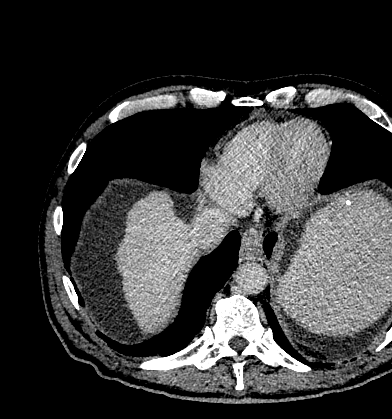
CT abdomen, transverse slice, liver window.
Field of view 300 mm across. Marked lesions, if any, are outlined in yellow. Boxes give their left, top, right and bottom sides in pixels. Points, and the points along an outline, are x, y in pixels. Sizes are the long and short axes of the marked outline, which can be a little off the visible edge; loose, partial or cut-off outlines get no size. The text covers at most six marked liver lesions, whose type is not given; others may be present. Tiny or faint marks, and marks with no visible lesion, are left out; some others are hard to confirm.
- Findings: No liver lesion is outlined on this slice.